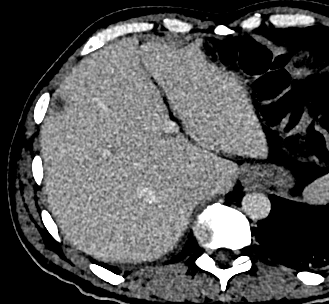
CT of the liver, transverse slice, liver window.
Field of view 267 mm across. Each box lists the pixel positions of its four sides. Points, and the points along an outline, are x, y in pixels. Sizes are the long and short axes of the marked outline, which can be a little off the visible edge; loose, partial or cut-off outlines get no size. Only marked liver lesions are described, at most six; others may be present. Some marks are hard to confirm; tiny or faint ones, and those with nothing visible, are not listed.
FINDINGS: There is a rounded hypoattenuating focal lesion in the right hepatic lobe, toward the front, measuring about 14 by 12 mm. It is hypoattenuating to the liver parenchyma by about 50 HU (40 versus 90 HU). Its edge follows (58, 96) (64, 100) (65, 106) (63, 110) (60, 112) (55, 112) (52, 110) (51, 105) (52, 101).
Summary: Rounded hypoattenuating focal lesion, 1.4 cm, in the right hepatic lobe.